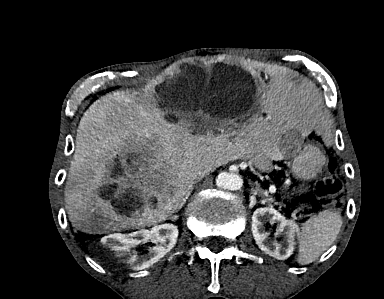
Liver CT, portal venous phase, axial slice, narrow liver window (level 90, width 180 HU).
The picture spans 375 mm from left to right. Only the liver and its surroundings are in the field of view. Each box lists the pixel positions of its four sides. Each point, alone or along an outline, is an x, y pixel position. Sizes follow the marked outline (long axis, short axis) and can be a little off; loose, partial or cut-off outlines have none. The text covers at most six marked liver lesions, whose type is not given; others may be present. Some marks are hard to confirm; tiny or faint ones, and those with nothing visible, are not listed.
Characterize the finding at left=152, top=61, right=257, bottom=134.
Oval hypoattenuating, poorly enhancing mass lesion mostly in the left hepatic lobe, about 105 by 74 mm. Its attenuation is about 35 HU; the adjacent liver is about 95 HU.
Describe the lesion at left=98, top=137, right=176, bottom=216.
Hypoattenuating mass lesion mostly in the right hepatic lobe, about 83 by 74 mm. Its attenuation is about 75 HU; the adjacent liver is about 100 HU. It is partially enhancing, ranging from about 30 to 95 HU.
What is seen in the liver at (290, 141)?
Rounded hypoattenuating focal lesion in the left lobe. It is larger on the slices above. It measures about 70 HU against about 90 HU in the liver around it.